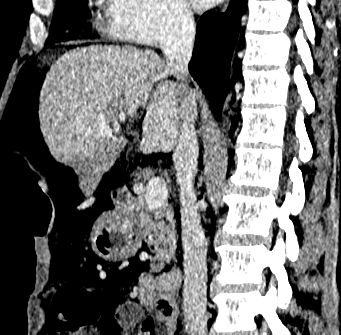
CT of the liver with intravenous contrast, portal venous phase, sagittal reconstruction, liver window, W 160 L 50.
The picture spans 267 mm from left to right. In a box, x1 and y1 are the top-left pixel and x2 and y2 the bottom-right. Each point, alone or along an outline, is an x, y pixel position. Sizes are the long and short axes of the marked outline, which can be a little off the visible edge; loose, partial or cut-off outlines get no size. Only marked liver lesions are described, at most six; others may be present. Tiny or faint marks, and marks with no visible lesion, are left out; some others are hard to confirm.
Findings: Hypoattenuating lesion in the left hepatic lobe, subcapsular. Its attenuation is about 50 HU; the adjacent liver is about 70 HU. Location on the image: (89, 166).
Conclusion: Hypoattenuating lesion in the left hepatic lobe.